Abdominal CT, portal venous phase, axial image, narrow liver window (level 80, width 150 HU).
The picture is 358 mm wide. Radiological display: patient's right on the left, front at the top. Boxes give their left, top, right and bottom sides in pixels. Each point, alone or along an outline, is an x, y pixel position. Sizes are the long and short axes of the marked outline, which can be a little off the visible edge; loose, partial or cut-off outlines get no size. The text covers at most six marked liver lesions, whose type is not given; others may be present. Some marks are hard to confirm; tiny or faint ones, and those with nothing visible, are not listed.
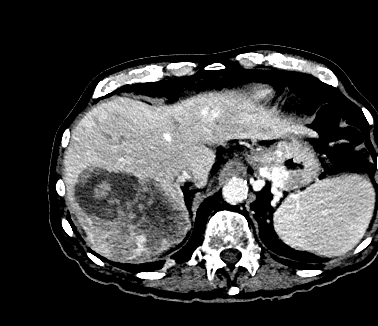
A large hypoattenuating, poorly enhancing mass lesion is seen in the right hepatic lobe. Its attenuation is about 55 HU; the adjacent liver is about 105 HU. It lies at (132, 206).